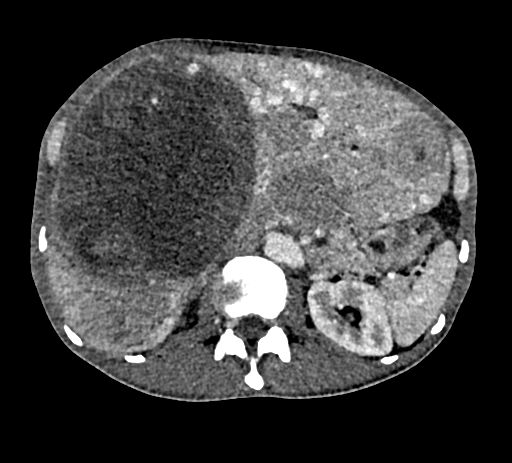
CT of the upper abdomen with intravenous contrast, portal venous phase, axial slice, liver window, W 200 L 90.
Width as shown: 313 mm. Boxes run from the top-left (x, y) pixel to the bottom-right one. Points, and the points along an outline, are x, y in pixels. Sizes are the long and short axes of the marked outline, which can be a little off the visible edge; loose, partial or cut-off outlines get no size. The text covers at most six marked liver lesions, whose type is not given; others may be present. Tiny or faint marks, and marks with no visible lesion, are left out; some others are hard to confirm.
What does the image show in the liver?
There are four marked areas on this slice; they are parts of two liver lesions. (1a) Large hypoattenuating part in the liver, at (155, 178). (1b) Hypoattenuating part in the liver, at (303, 192). (2) Hypoattenuating mass, in the left liver lobe, at (415, 148). (1c) Hypoattenuating part in the left hepatic lobe, at (288, 129).
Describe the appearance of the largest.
Part 1a is hypoattenuating to the liver parenchyma by about 55 HU (40 versus 95 HU). It is partially enhancing, ranging from about 20 to 75 HU.